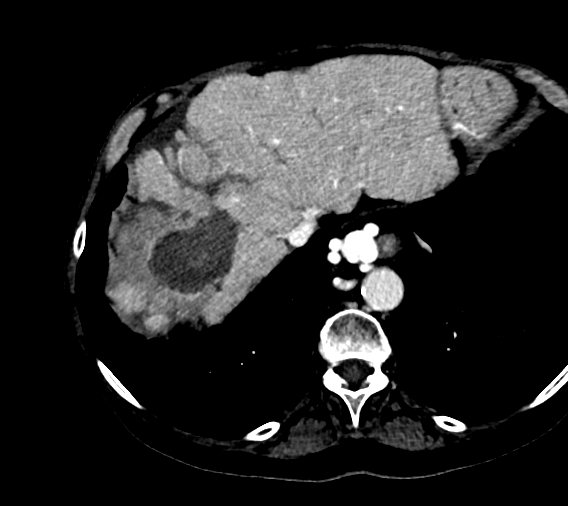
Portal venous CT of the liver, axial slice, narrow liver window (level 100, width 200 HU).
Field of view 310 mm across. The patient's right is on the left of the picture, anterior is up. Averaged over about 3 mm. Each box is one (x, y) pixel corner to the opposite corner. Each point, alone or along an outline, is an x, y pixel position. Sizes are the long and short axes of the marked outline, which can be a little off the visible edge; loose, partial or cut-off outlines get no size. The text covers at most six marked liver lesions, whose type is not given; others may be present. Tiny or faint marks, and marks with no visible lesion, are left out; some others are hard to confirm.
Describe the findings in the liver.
Two focal liver lesions are marked on this slice. (1) 54 x 36 mm ovoid poorly enhancing, hypoattenuating lesion in the right hepatic lobe, within (148, 210) to (237, 292). (2) Hypoattenuating focal lesion in the right hepatic lobe, subcapsular, at (134, 320).
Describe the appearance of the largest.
Lesion 1 measures about 45 HU against about 105 HU in the liver around it. It is well circumscribed.